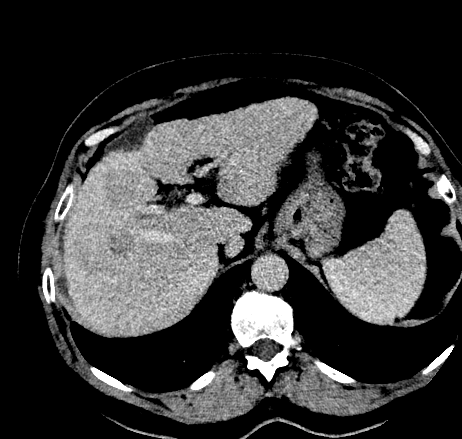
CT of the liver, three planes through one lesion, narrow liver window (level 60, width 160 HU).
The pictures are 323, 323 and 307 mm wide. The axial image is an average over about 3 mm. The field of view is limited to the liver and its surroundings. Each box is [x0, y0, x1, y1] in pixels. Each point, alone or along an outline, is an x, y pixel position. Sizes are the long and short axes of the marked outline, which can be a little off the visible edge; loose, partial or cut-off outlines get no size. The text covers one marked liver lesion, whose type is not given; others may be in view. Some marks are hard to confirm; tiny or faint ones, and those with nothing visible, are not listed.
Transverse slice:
This slice shows a rounded hypoattenuating lesion in the right lobe, about 1.7 x 1.5 cm. Its attenuation is about 65 HU; the adjacent liver is about 85 HU. Its bounding box is [109, 234, 131, 254].
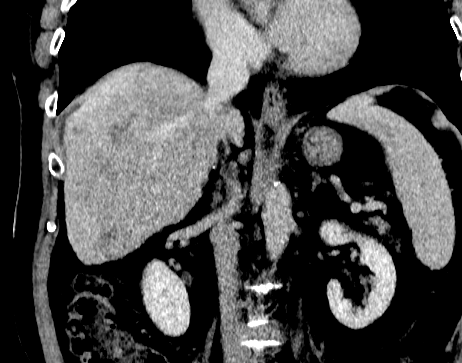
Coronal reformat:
1.7 x 1.6 cm. Location on the image: [109, 122, 131, 143].
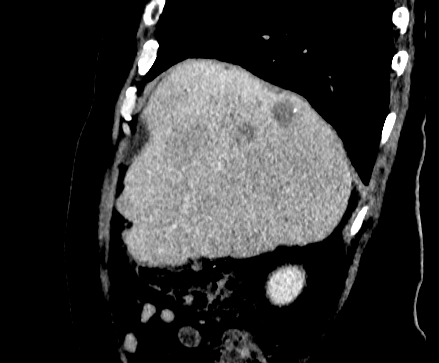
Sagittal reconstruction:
1.6 x 1.5 cm. Location on the image: [234, 122, 254, 142].
Conclusion: The lesion has a longest axial diameter of 17 mm over all slices, spans 16 mm from top to bottom and holds about 2 mL.